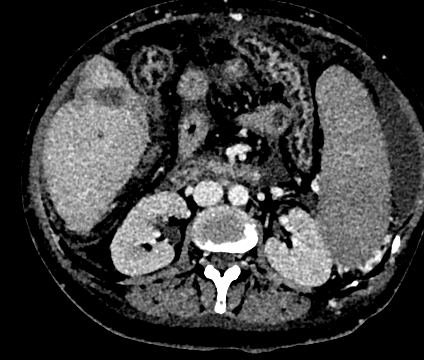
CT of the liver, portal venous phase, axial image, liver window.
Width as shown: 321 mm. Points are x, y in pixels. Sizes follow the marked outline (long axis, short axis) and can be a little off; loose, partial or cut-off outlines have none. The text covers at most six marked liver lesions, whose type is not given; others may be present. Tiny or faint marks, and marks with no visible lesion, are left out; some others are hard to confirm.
A poorly enhancing, hypoattenuating lesion is seen mainly in the right lobe. Its attenuation is about 50 HU; the adjacent liver is about 90 HU. It could be a cluster of lesions or two adjacent lesions that have merged. It lies at (111, 96).